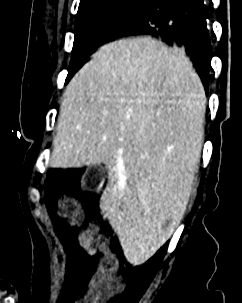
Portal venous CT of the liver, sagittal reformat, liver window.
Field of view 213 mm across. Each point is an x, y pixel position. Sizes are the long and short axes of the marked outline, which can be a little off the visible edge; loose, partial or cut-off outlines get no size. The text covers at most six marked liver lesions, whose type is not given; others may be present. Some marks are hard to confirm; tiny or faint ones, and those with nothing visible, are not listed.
FINDINGS: A hypoattenuating lesion is seen in the right lobe, posteriorly; it measures about 1.1 x 0.8 cm on this plane. It is hypoattenuating to the liver parenchyma by about 30 HU (75 versus 105 HU). It lies at (166, 224).
Impression: Hypoattenuating lesion in the right lobe, 1.1 cm on this plane.